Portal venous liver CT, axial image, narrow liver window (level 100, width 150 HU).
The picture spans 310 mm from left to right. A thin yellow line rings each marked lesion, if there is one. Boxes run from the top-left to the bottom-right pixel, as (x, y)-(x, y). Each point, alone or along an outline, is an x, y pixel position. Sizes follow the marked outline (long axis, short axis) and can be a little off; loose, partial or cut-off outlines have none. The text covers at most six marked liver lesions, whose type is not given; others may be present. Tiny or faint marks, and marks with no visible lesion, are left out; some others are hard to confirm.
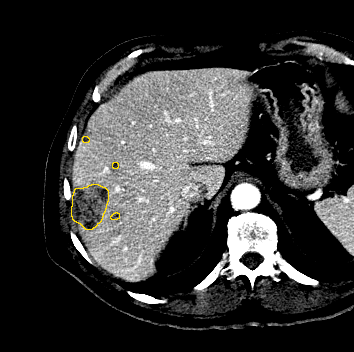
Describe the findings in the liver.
There are four marked areas on this slice; they are parts of three liver lesions. (1a) 3.9 x 3.0 cm oval hypoattenuating part in the right lobe, at (89, 204). (1b) Hypoattenuating part, 0.7 x 0.4 cm, in the right hepatic lobe, at (115, 216). (2) 0.5 cm hypoattenuating lesion in the right liver lobe, at (85, 139). (3) 0.5 cm hypoattenuating lesion in the right lobe, at (115, 165). At this size, lesions 2 and 3 are too small to characterize.
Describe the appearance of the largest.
Part 1a is hypoattenuating to the liver parenchyma by about 50 HU (70 versus 120 HU).